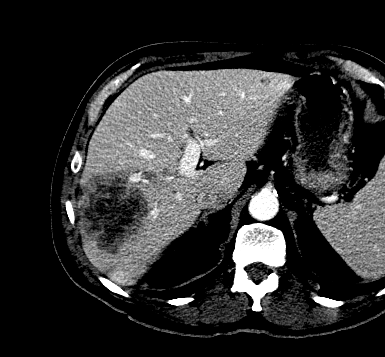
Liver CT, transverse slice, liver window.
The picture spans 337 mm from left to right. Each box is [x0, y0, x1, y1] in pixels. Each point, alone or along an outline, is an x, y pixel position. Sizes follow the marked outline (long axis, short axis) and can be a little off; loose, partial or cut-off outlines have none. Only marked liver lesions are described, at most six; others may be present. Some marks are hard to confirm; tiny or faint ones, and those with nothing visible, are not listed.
This slice shows two marked liver lesions. (1) Rounded hypoattenuating lesion, 72 x 60 mm, in the right lobe, outline 108,172 125,173 129,184 138,188 141,191 148,205 148,213 143,220 137,233 124,242 118,251 115,253 108,252 100,248 97,245 95,239 84,231 81,224 80,214 82,189 84,185 92,176. (2) 6 mm hypoattenuating lesion in the left liver lobe, outline 263,78 266,78 267,81 263,83 261,82 261,79. Lesion 2 is too small to characterize. Lesion 1 is hypoattenuating to the liver parenchyma by about 55 HU (50 versus 105 HU).